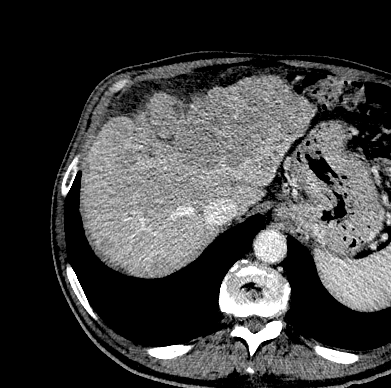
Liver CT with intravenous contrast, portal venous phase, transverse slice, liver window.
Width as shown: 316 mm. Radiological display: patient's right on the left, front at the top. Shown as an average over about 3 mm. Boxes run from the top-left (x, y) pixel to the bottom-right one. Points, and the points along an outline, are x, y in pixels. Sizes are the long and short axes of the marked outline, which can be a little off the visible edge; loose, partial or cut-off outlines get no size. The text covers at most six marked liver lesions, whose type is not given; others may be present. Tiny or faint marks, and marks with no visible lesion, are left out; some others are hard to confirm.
FINDINGS: Large slightly hypoattenuating lesion mainly in the left lobe. It is hypoattenuating to the liver parenchyma by about 10 HU (65 versus 75 HU). Position: (244, 124).
IMPRESSION: Large slightly hypoattenuating lesion mainly in the left lobe on this slice.